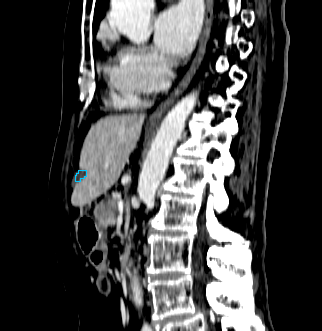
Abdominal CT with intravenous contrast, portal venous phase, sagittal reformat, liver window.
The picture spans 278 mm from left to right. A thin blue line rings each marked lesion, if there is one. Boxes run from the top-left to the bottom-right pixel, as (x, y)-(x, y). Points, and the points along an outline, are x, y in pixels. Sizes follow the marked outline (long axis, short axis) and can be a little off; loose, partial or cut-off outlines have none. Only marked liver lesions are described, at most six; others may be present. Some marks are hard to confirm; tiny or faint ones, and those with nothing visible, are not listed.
This plane shows a hypoattenuating lesion in the left liver lobe, about 11 x 6 mm.